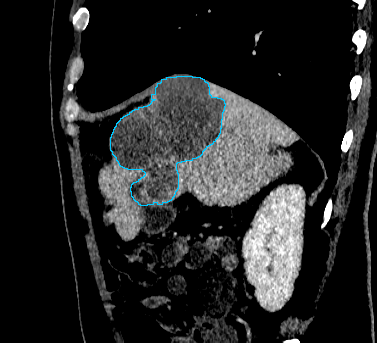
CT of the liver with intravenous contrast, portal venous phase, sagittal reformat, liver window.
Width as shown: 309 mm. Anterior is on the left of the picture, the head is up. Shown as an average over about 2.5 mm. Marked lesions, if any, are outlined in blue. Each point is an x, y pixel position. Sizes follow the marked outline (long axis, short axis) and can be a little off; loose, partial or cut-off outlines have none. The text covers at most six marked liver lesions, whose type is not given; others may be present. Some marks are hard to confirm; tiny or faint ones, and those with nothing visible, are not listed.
- Findings: This plane shows a lobulated hypoattenuating, poorly enhancing lesion in the right hepatic lobe, subcapsular, about 114 x 71 mm overall.
- Appearance: It is hypoattenuating to the liver parenchyma by about 50 HU (50 versus 100 HU). It may consist of adjoining lesions.
- Impression: Lobulated hypoattenuating, poorly enhancing lesion in the right hepatic lobe, 11.4 cm on this plane.